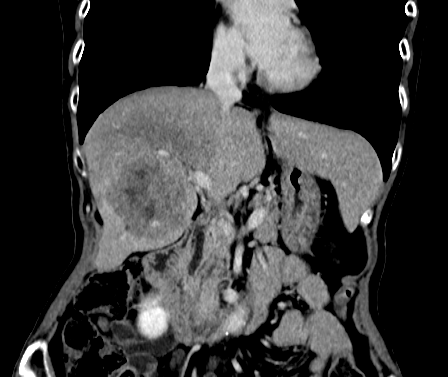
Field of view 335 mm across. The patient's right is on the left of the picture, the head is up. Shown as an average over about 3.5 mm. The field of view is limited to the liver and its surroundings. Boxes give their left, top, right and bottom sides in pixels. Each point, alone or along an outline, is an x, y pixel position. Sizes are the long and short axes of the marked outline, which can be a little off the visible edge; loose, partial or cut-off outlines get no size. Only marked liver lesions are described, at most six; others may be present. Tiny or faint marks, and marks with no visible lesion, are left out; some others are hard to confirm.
CT abdomen, portal venous phase, coronal reformat, liver window.
FINDINGS: This plane shows a rounded faintly hypoattenuating lesion mostly in the right hepatic lobe, about 64 x 58 mm. It measures about 70 HU against about 85 HU in the liver around it. Location on the image: left=107, top=159, right=186, bottom=240.
IMPRESSION: Rounded faintly hypoattenuating lesion, 6.4 cm, mostly in the right hepatic lobe.